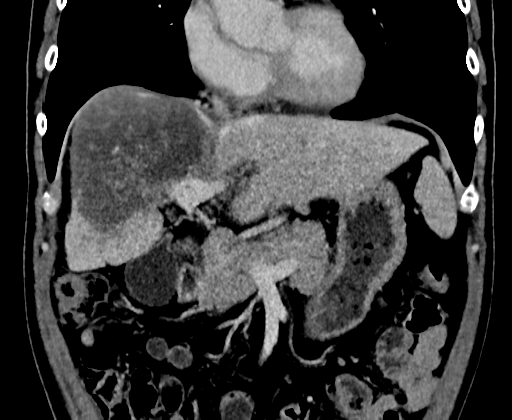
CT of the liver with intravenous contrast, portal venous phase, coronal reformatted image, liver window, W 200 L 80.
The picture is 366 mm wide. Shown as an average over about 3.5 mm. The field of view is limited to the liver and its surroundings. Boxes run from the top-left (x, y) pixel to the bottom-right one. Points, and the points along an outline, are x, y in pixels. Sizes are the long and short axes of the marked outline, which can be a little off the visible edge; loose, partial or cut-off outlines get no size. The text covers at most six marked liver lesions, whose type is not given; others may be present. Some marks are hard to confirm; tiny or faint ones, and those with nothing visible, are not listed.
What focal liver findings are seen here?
Large poorly enhancing, hypoattenuating lesion mostly in the right hepatic lobe, subcapsular.
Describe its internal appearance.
It measures about 45 HU against about 95 HU in the liver around it.
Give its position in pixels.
It lies at (129, 147).